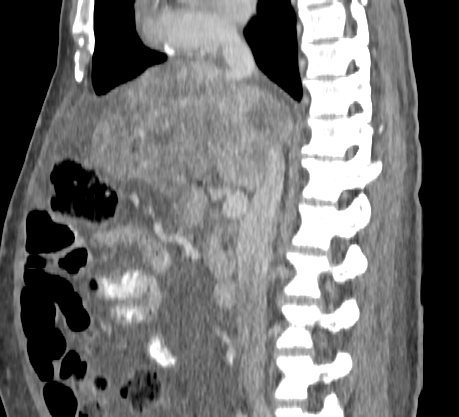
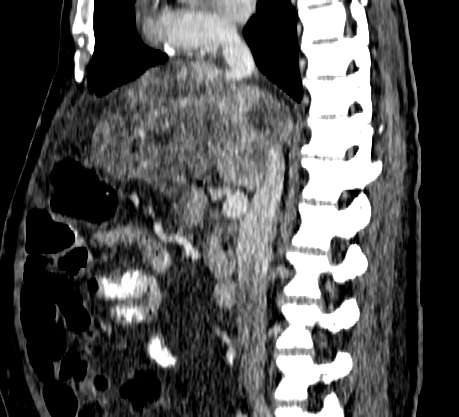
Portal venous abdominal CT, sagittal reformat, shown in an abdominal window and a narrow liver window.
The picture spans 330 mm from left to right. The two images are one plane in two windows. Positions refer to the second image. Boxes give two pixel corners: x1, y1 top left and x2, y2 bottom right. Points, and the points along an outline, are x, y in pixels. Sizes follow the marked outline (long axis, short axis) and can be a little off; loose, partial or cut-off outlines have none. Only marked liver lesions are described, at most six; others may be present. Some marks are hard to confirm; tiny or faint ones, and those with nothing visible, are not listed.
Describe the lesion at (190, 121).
Large lobulated hypoattenuating lesion in the left liver lobe. It measures about 65 HU against about 95 HU in the liver around it. It is partially enhancing, ranging from about 30 to 90 HU. It could be a cluster of lesions or two adjacent lesions that have merged.
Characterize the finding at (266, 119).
Large hypoattenuating mass lesion in the liver. It measures about 70 HU against about 105 HU in the liver around it. It shows heterogeneous contrast enhancement, from about 40 to 105 HU. It may consist of adjoining lesions.